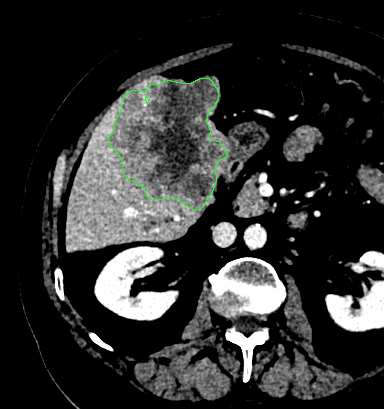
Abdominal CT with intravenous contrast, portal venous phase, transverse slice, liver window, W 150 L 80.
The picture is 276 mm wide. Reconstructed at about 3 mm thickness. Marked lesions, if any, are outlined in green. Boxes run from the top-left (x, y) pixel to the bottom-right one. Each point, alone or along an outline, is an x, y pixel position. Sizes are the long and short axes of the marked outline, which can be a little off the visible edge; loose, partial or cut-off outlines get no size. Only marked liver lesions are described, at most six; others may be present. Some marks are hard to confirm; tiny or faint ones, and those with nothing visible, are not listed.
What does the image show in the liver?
Hypoattenuating mass lesion in the liver, about 9.7 x 8.5 cm.
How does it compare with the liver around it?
It measures about 60 HU against about 100 HU in the liver around it. It enhances only in part, measuring from about 25 to 95 HU.